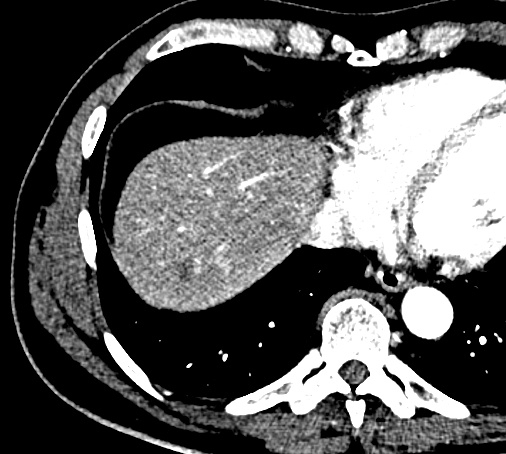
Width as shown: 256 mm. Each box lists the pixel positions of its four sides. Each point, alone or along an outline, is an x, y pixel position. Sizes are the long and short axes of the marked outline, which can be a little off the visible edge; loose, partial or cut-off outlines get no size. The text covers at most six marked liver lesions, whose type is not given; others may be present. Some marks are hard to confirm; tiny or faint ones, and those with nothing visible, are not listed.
Abdominal CT, transverse slice, narrow liver window (level 80, width 200 HU).
Hypoattenuating lesion in the right liver lobe, about 10 x 9 mm. It is hypoattenuating to the liver parenchyma by about 40 HU (55 versus 95 HU). Location on the image: left=176, top=261, right=192, bottom=280.